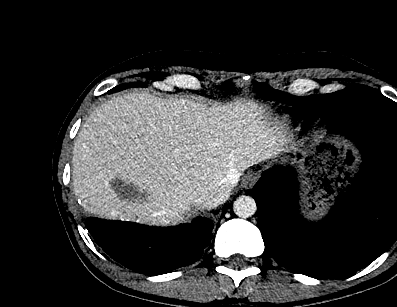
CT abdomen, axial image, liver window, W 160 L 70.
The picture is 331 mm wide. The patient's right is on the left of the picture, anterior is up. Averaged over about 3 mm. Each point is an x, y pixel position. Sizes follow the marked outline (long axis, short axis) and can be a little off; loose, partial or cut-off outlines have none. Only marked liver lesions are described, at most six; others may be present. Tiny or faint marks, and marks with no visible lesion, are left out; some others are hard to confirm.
FINDINGS: This slice shows a hypoattenuating mass lesion in the right liver lobe, posteriorly, about 3.5 x 1.7 cm. Its attenuation is about 50 HU; the adjacent liver is about 95 HU.
IMPRESSION: Hypoattenuating mass lesion, 3.5 cm, in the right liver lobe.